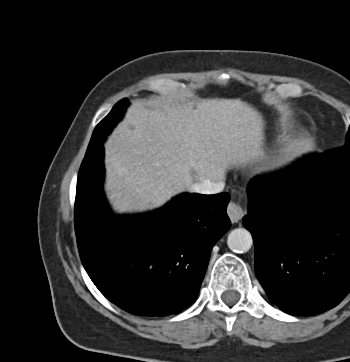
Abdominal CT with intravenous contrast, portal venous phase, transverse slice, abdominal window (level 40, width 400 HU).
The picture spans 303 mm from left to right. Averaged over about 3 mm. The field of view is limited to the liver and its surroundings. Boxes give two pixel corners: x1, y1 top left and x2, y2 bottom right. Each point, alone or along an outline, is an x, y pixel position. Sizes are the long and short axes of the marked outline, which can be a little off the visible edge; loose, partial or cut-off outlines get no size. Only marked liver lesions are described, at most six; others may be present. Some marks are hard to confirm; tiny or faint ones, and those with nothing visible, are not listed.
- Findings: Three focal liver lesions are marked on this slice. (1) Hypoattenuating, poorly enhancing lesion, 15 x 6 mm, in the liver, outline 189,168 194,168 194,171 197,174 199,179 198,182 195,182 190,176. (2) 6 mm hypoattenuating lesion in the left liver lobe, outline 193,104 196,104 198,106 197,109 194,110 192,108. (3) 6 mm hypoattenuating focal lesion in the liver, outline 129,125 132,125 134,128 132,130 129,129 128,128. Lesions 2 and 3 are too small to characterize.
- Appearance: Lesion 1 measures about 55 HU against about 90 HU in the liver around it.
- Impression: Three liver lesions, the largest 1.5 cm on this slice. All are hypoattenuating to the liver.